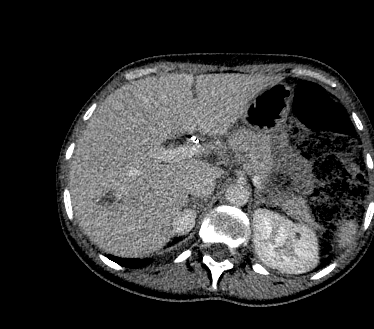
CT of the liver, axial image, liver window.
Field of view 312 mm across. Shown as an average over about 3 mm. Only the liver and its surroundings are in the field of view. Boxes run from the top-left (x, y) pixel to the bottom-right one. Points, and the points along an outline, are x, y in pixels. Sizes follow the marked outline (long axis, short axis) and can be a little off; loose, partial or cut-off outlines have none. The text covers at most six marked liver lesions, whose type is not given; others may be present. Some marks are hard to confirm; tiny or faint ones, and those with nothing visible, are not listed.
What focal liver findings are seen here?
This slice shows a hypoattenuating focal lesion in the right hepatic lobe, about 15 x 14 mm.
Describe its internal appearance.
Its attenuation is about 45 HU; the adjacent liver is about 90 HU.
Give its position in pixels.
It lies within (100, 190) to (116, 206).